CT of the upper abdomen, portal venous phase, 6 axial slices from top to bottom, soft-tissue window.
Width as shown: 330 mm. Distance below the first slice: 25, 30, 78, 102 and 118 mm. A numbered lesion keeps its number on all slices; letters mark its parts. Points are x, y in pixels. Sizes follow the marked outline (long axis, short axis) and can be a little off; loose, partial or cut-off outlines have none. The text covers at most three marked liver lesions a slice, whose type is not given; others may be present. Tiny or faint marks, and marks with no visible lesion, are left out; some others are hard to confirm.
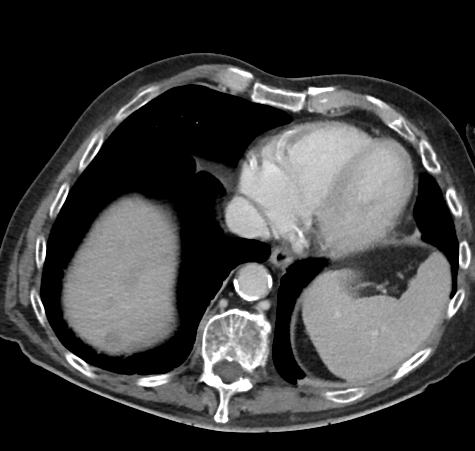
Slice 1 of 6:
This slice shows at least two marked liver lesions. (1) Hypoattenuating lesion, 18 x 10 mm, in the right lobe, at (128, 282). (2) Hypoattenuating lesion, in the right liver lobe, toward the back, at (110, 339). Lesion 1 measures about 75 HU against about 95 HU in the liver around it.
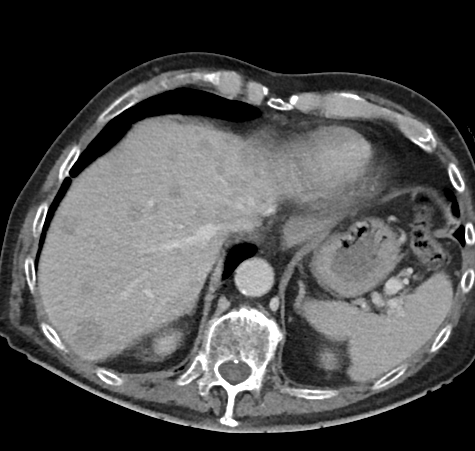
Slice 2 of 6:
This slice shows at least eight marked areas, which belong to at least six liver lesions. (3) 24 x 20 mm hypoattenuating focal lesion in the right liver lobe, posteriorly, at (88, 333). (4a) Lobulated hypoattenuating part in the left lobe, at (249, 156). (4b) Faintly hypoattenuating part, in the left hepatic lobe, at (205, 147). Lesion 3 is hypoattenuating to the liver parenchyma by about 25 HU (75 versus 100 HU).
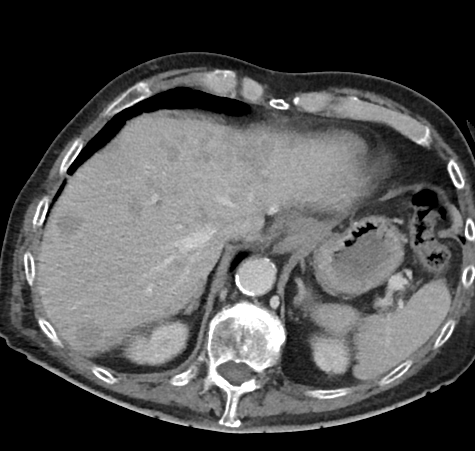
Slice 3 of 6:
This slice shows at least six marked areas, which belong to at least five liver lesions. (4a) Lobulated hypoattenuating part, in the left liver lobe, at (235, 149). (3) Rounded hypoattenuating lesion, 21 x 19 mm, in the right lobe, posteriorly, at (88, 334). (5) 19 x 16 mm rounded hypoattenuating focal lesion in the right hepatic lobe, at (68, 224). Part 4a's attenuation is about 85 HU; the adjacent liver is about 105 HU. It could be a cluster of lesions or two adjacent lesions that have merged.
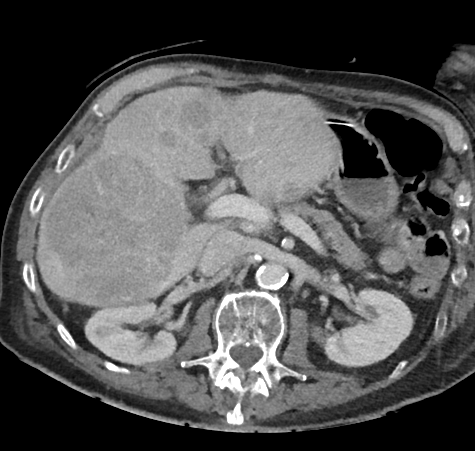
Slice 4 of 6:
This slice shows four marked areas, which belong to three liver lesions. (6) 104 x 96 mm rounded hypoattenuating mass mainly in the right lobe, at (114, 223). (7a) Rounded hypoattenuating part, 24 x 21 mm, in the left liver lobe, at (195, 114). (7b) Rounded hypoattenuating part, 13 x 12 mm, in the liver, at (168, 138). Lesion 6 is hypoattenuating to the liver parenchyma by about 25 HU (85 versus 110 HU).
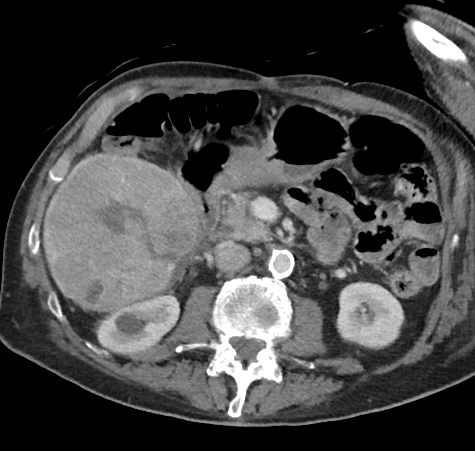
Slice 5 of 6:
(6) Mass lesion mainly in the right lobe, subcapsular, about 110 x 104 mm. It enhances unevenly, from about 45 to 100 HU.
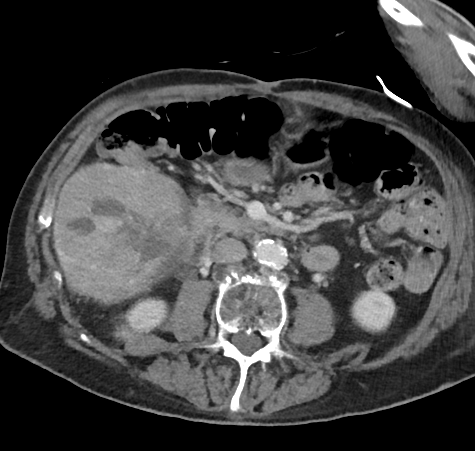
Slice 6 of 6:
(6) A round lesion is seen mostly in the right hepatic lobe, abutting the liver capsule; it measures about 99 x 95 mm on this slice. It is partially enhancing, ranging from about 30 to 100 HU.
IMPRESSION: More than 15 liver lesions are marked in the scan in both lobes. The largest spans 116 mm transverse, 111 mm anteroposterior and 122 mm craniocaudal, volume about 600 mL.